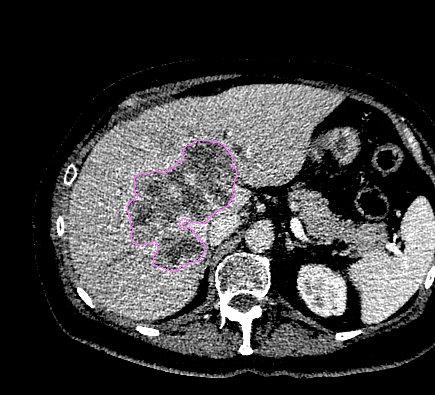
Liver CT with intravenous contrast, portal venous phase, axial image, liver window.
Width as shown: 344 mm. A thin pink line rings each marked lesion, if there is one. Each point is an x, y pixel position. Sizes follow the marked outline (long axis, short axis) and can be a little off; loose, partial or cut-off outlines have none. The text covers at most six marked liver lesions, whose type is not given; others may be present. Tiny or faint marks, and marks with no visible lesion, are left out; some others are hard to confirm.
On this image: There is a hypoattenuating lesion in the liver, measuring about 10.9 x 6.8 cm overall. Its attenuation is about 60 HU; the adjacent liver is about 95 HU. It is partially enhancing, ranging from about 15 to 105 HU. Its outline is notched, as when neighboring lesions touch.
Conclusion: Hypoattenuating lesion, 10.9 cm, in the liver.